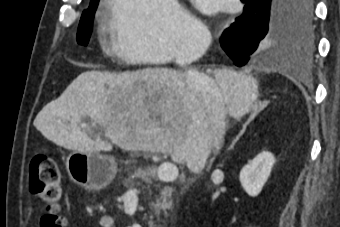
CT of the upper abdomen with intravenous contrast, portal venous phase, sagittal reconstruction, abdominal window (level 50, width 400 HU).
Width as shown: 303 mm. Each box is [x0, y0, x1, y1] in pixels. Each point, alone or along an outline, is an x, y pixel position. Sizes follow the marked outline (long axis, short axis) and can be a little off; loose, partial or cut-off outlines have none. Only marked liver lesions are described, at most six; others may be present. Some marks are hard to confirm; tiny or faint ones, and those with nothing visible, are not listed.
On this image: This plane shows a hypoattenuating lesion in the liver, about 86 by 68 mm. Its attenuation is about 75 HU; the adjacent liver is about 100 HU. Its edge follows 149,76 156,77 169,86 176,87 177,90 183,95 190,110 192,121 189,125 187,136 182,144 173,152 122,147 104,133 100,133 97,128 102,119 103,106 109,90 121,82 130,81 138,77.
Impression: Hypoattenuating lesion in the liver, 8.6 cm on this plane.